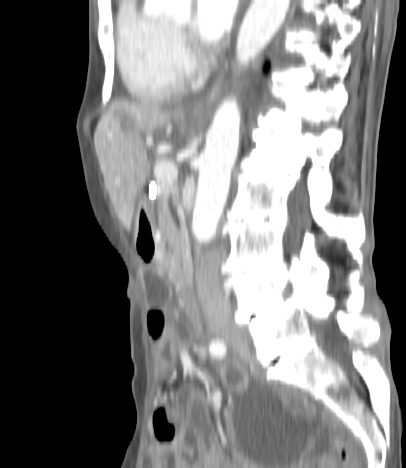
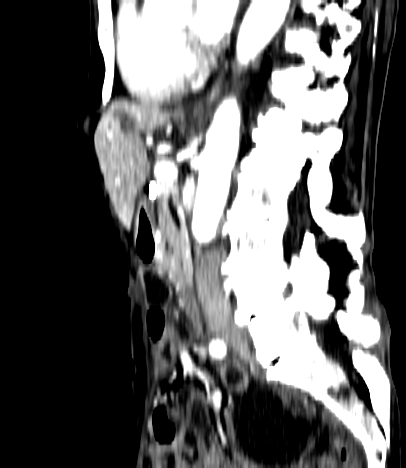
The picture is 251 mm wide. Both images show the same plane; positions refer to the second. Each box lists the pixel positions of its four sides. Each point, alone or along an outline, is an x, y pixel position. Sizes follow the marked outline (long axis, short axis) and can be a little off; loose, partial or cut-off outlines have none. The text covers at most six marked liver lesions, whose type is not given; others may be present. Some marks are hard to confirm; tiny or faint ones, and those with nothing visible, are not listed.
CT of the liver, sagittal reformat, shown in an abdominal window and a narrow liver window.
- Findings: A hypoattenuating focal lesion is seen in the left lobe; it measures about 16 by 11 mm on this plane.
- Appearance: It is hypoattenuating to the liver parenchyma by about 45 HU (85 versus 130 HU).
- Position: (119, 109) (123, 109) (124, 113) (130, 113) (130, 116) (134, 121) (134, 128) (131, 129) (131, 132) (123, 132) (122, 128) (118, 128) (118, 125) (114, 120) (114, 113) (118, 113).
- Impression: Hypoattenuating focal lesion in the left lobe, 1.6 cm on this plane.